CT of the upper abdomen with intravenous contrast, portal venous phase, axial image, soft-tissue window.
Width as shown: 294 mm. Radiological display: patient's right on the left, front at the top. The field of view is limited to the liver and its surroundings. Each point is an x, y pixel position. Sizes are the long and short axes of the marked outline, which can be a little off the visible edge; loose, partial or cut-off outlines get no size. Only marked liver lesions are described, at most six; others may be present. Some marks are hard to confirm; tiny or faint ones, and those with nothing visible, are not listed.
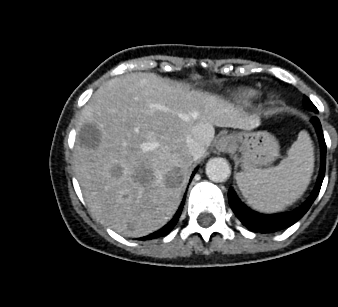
FINDINGS: There are five marked areas on this slice; they are parts of four liver lesions. (1) 2.4 x 2.3 cm poorly enhancing, hypoattenuating lesion in the right lobe, at (88, 136). (2a) Round hypoattenuating, poorly enhancing part, 2.1 x 1.9 cm, in the liver, at (173, 178). (2b) Round poorly enhancing, hypoattenuating part, 2.0 x 1.9 cm, in the right hepatic lobe, at (144, 176). (3) 1.2 x 1.2 cm round hypoattenuating, poorly enhancing focal lesion in the right hepatic lobe, at (116, 171). (4) Hypoattenuating lesion, 0.8 cm, in the right liver lobe, toward the back, at (131, 226). Lesion 1's attenuation is about 35 HU; the adjacent liver is about 85 HU.
Conclusion: Multiple liver lesions, up to 2.4 cm here. All are hypoattenuating to the liver.